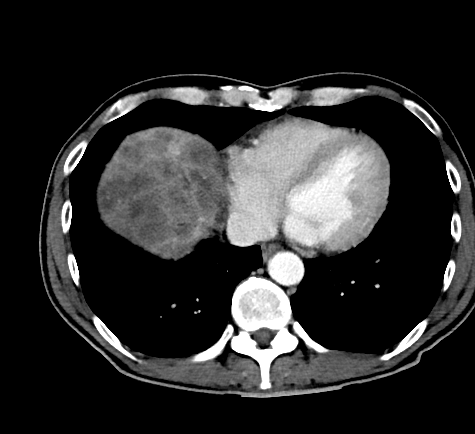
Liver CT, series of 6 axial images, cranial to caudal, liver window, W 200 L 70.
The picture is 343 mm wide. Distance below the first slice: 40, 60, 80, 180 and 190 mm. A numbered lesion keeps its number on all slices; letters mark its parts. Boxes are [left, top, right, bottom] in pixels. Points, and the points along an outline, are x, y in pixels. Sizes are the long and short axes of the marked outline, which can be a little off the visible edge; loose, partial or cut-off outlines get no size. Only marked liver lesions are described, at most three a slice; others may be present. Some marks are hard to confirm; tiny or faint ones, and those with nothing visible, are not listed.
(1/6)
(1) Large nearly isoattenuating lesion in the liver. Its attenuation is about 50 HU; the adjacent liver is about 55 HU. It lies at (164, 187).
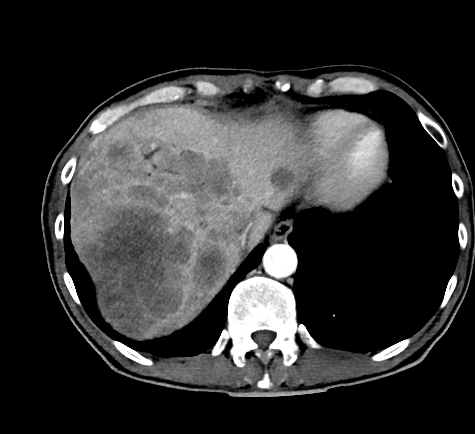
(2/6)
This slice shows at least four marked areas, which belong to at least two liver lesions. (1a) Large hypoattenuating part, mostly in the right hepatic lobe, at (139, 258). (1b) Rounded mildly hypoattenuating part, 2.4 x 2.1 cm, in the right hepatic lobe, within [106, 142, 135, 174]. (1c) Lobulated faintly hypoattenuating part, in the right hepatic lobe, at (95, 180). Part 1a's attenuation is about 50 HU; the adjacent liver is about 85 HU. It is heterogeneous, ranging from about 30 to 80 HU.
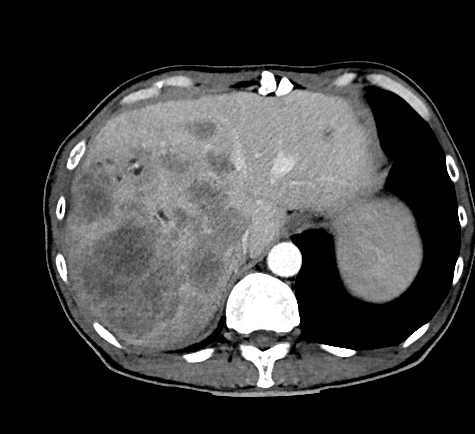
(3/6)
There are four marked areas on this slice; they are parts of three liver lesions. (1a) Large hypoattenuating part mostly in the right hepatic lobe, at (131, 273). (1b) Hypoattenuating part, 4.2 x 2.7 cm, in the right hepatic lobe, within [75, 164, 113, 221]. (2) Hypoattenuating focal lesion, 2.0 x 1.4 cm, mainly in the left lobe, within [188, 121, 215, 140]. Part 1a measures about 60 HU against about 85 HU in the liver around it. It may consist of adjoining lesions.
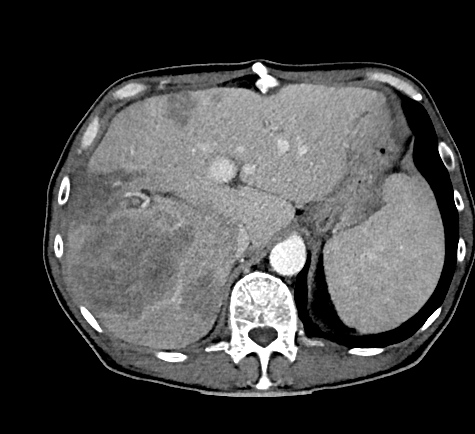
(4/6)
There are at least four marked areas on this slice; they are parts of at least two liver lesions. (1a) Lobulated slightly hypoattenuating part, 10.6 x 9.3 cm overall, mainly in the right lobe, within [72, 174, 195, 316]. (1b) Faintly hypoattenuating part, 3.3 x 3.0 cm, mainly in the right lobe, within [182, 272, 222, 317]. (3) Hypoattenuating focal lesion, 2.5 x 2.1 cm, in the liver, within [165, 91, 195, 125]. Part 1a measures about 60 HU against about 75 HU in the liver around it. It may consist of adjoining lesions.
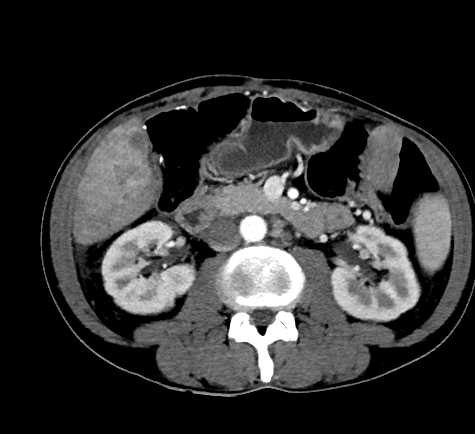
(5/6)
(4) There is a round hypoattenuating lesion in the right lobe, measuring about 1.3 x 1.2 cm. It is hypoattenuating to the liver parenchyma by about 30 HU (50 versus 80 HU). Position: [129, 133, 146, 148].
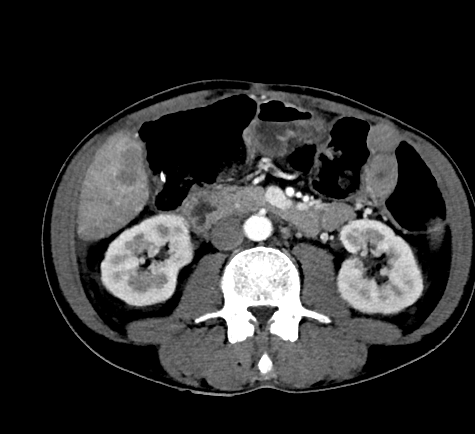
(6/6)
(5) A rounded hypoattenuating focal lesion is seen in the right hepatic lobe; it measures about 1.6 x 1.4 cm on this slice. It measures about 60 HU against about 80 HU in the liver around it. Location on the image: [118, 167, 139, 185].
Impression: These slices show seven marked liver lesions in both lobes.